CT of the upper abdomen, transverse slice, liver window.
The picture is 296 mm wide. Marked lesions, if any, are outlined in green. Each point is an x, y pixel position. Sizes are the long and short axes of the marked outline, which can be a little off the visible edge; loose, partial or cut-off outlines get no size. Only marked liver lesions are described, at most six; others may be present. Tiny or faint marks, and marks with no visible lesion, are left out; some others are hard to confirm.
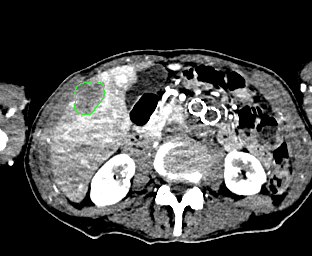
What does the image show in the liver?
There is an ovoid hypoattenuating mass in the right hepatic lobe, measuring about 3.4 x 2.5 cm.
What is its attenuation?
Its attenuation is about 65 HU; the adjacent liver is about 90 HU.